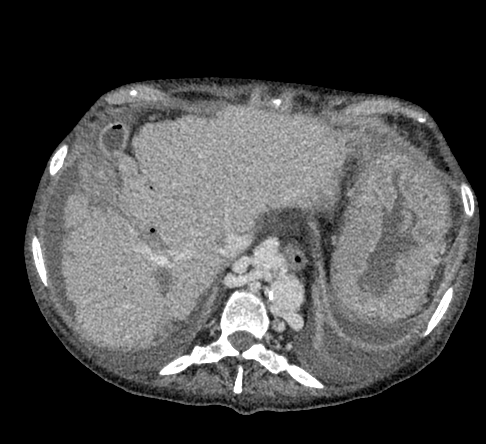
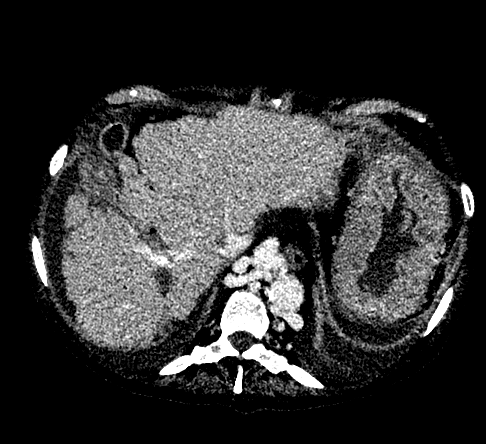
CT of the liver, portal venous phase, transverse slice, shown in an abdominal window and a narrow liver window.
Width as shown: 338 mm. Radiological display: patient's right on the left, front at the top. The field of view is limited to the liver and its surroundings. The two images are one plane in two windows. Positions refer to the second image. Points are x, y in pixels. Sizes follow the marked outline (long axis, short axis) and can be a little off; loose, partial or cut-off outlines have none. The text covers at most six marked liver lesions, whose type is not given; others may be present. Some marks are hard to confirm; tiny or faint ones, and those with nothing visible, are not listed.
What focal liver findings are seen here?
There is an ovoid poorly enhancing, hypoattenuating focal lesion in the right hepatic lobe. It is larger on the slices above.
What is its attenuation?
It is hypoattenuating to the liver parenchyma by about 55 HU (50 versus 105 HU).
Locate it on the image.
Position: (164, 278).